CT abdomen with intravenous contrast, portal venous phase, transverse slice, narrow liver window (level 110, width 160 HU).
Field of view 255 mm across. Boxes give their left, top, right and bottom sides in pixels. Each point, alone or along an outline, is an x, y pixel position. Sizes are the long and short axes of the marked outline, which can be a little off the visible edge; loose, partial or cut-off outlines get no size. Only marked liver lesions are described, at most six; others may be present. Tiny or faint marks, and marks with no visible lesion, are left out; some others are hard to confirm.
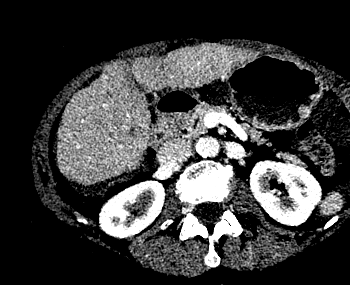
On this image: There is a hypoattenuating focal lesion in the right liver lobe. It is larger on the slices below. Position: (132, 130).
Impression: Hypoattenuating focal lesion in the right liver lobe on this slice.